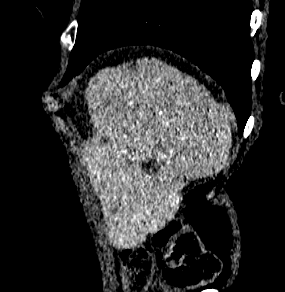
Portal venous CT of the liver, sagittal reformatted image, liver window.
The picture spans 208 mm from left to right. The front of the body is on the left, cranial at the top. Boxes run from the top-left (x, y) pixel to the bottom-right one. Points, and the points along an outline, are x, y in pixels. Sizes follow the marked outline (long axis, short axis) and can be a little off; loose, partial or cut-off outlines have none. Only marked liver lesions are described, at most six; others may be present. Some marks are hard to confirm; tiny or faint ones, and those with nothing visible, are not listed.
Three marked liver lesions are seen on this plane. (1) Hypoattenuating lesion, 15 x 13 mm, in the right liver lobe, within (141, 158) to (160, 174). (2) 6 mm hypoattenuating focal lesion in the right lobe, within (102, 137) to (108, 143). (3) Hypoattenuating lesion, in the right lobe, at (160, 147). This plane passes near its edge. At this size, lesion 2 is too small to characterize. Lesion 1 is hypoattenuating to the liver parenchyma by about 60 HU (60 versus 120 HU). Its margin is well defined.